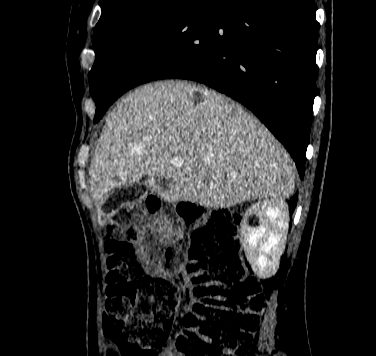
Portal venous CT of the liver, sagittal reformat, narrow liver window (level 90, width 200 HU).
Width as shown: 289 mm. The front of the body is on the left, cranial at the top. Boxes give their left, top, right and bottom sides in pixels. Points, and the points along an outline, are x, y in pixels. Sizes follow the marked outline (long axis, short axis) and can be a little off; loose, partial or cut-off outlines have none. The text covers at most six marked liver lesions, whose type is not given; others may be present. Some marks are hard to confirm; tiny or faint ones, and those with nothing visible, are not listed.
{"findings": "Three focal liver lesions are marked on this plane. (1) Hypoattenuating, poorly enhancing lesion, 1.3 x 1.2 cm, in the right hepatic lobe, outline (158, 176) (170, 178) (171, 184) (166, 191) (161, 191) (158, 187) (156, 183) (156, 178). (2) 1.2 x 0.8 cm oval hypoattenuating, poorly enhancing lesion in the right lobe, outline (194, 91) (202, 92) (202, 101) (197, 103) (196, 105) (192, 99). (3) Hypoattenuating lesion in the liver, at (116, 178). This plane passes near its edge.", "appearance": "Lesion 1 measures about 55 HU against about 100 HU in the liver around it.", "impression": "Multiple liver lesions, up to 1.3 cm here. All are hypoattenuating to the liver."}